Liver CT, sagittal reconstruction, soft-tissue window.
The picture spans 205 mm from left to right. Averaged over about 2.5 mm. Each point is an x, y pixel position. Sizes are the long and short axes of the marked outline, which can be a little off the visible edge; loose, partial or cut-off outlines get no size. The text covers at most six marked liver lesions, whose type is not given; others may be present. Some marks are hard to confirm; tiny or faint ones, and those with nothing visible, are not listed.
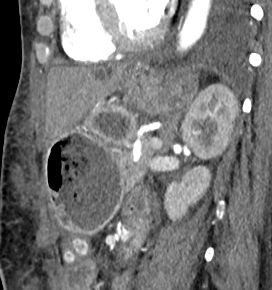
A hypoattenuating focal lesion is seen in the left lobe; it measures about 13 x 9 mm on this plane. It is hypoattenuating to the liver parenchyma by about 45 HU (20 versus 65 HU). Location on the image: (101, 74).